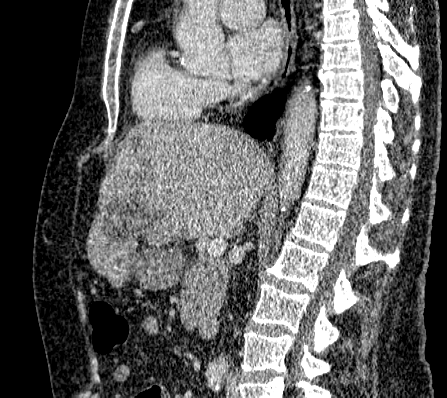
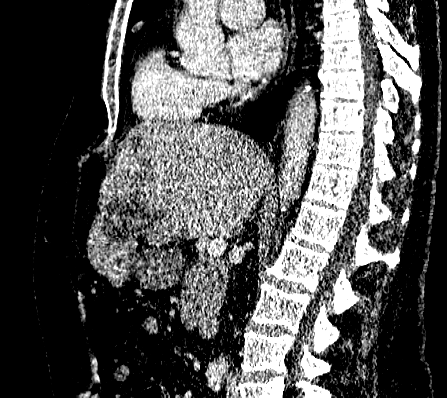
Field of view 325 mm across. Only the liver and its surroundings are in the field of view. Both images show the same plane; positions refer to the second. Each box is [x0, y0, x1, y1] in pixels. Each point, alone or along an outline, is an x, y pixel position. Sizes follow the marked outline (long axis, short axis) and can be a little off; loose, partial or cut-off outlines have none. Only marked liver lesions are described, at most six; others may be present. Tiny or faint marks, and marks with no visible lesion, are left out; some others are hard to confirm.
CT abdomen, portal venous phase, sagittal reconstruction, shown in an abdominal window and a narrow liver window.
On this image: This plane shows two marked liver lesions. (1) Hypoattenuating mass lesion, in the left hepatic lobe, subcapsular, at (124, 218). (2) Round hypoattenuating lesion in the left hepatic lobe, at (135, 143). Only its margin lies in this plane. Lesion 1 measures about 45 HU against about 80 HU in the liver around it. It enhances only in part, measuring from about -5 to 90 HU.
IMPRESSION: Two liver lesions in the left lobe on this plane.